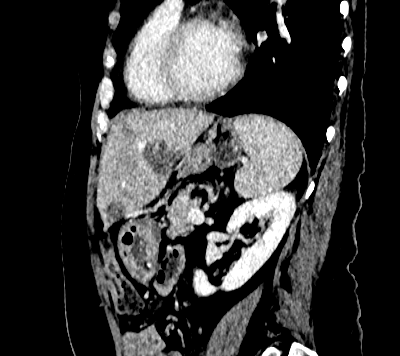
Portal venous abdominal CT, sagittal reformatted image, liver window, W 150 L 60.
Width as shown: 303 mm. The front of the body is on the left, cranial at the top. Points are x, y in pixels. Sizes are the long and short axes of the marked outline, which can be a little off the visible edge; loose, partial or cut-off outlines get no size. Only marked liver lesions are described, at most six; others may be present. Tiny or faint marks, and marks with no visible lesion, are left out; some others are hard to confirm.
This plane shows two marked liver lesions. (1) Hypoattenuating, poorly enhancing lesion, 3.0 x 2.5 cm, in the left hepatic lobe, at (161, 158). (2) Poorly enhancing, hypoattenuating lesion, 1.6 x 1.4 cm, in the left lobe, subcapsular, at (115, 210). Lesion 1's attenuation is about 45 HU; the adjacent liver is about 85 HU.